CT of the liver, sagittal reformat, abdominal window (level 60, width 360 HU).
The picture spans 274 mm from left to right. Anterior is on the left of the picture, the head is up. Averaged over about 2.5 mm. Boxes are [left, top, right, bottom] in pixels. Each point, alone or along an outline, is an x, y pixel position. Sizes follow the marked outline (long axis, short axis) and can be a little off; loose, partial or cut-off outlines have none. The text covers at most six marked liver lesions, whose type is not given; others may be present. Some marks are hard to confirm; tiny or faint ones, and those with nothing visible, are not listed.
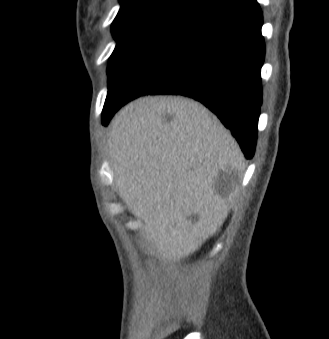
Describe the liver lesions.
This plane shows at least three marked liver lesions. (1) 2.6 x 2.2 cm hypoattenuating lesion in the right hepatic lobe, toward the back, outline 227,167 237,171 240,175 240,181 235,190 230,193 228,196 221,197 214,191 212,185 213,176 219,169. (2) 1.1 x 1.0 cm round hypoattenuating lesion in the right hepatic lobe, outline 165,113 172,113 174,115 173,120 170,121 169,123 164,123 162,120 162,115. (3) Round hypoattenuating focal lesion, 1.0 x 0.9 cm, in the right lobe, outline 191,213 197,213 198,220 196,222 191,222 188,220 187,216 190,215.
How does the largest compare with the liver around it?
Lesion 1 is hypoattenuating to the liver parenchyma by about 55 HU (35 versus 90 HU).